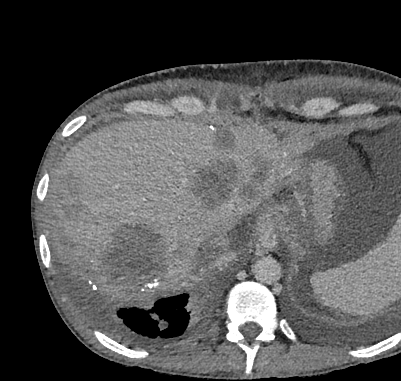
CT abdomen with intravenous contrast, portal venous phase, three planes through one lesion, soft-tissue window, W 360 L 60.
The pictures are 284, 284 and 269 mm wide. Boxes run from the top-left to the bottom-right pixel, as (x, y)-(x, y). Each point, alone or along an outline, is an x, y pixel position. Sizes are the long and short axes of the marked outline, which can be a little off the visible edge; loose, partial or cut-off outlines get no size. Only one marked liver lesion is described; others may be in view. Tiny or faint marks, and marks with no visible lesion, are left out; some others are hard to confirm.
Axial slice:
This slice shows a hypoattenuating, poorly enhancing lesion in the left liver lobe, about 1.6 x 1.4 cm. Its attenuation is about 40 HU; the adjacent liver is about 80 HU. Location on the image: (215, 129)-(234, 150).
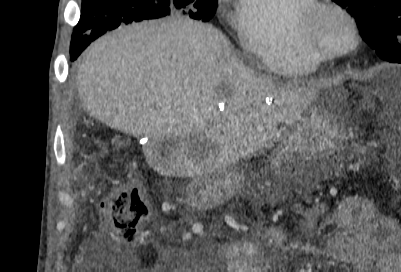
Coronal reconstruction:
1.4 x 1.3 cm. Position: (215, 81)-(234, 98).
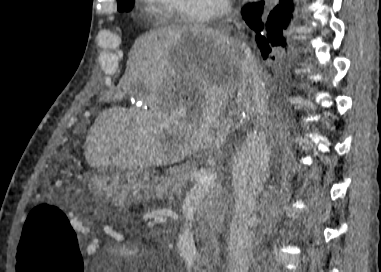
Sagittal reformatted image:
1.7 x 1.3 cm. Position: (129, 78)-(150, 99).
Conclusion: The lesion has a longest axial diameter of 16 mm over all slices, spans 16 mm from top to bottom and holds about 1.6 mL.